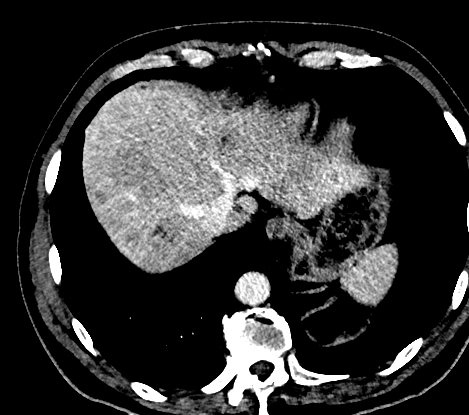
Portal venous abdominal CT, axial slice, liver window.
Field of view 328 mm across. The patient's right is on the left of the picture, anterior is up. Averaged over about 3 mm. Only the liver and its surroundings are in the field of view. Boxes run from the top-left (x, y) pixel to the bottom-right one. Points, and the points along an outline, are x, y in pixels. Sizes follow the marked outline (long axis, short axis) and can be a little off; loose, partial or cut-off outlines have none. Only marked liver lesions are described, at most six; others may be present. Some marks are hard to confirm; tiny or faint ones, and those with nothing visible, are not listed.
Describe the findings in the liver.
Four marked liver lesions are seen on this slice. (1) Mildly hypoattenuating lesion mostly in the right hepatic lobe, at (128, 166). (2) Slightly hypoattenuating focal lesion mainly in the right lobe, at (168, 231). (3) Hypoattenuating lesion, 0.9 x 0.7 cm, in the right hepatic lobe, outline 97,192 101,192 105,195 104,201 100,202 95,198 95,193. (4) 0.7 cm hypoattenuating lesion in the left hepatic lobe, within (220, 137) to (229, 145). Lesions 3 and 4 are too small to characterize.
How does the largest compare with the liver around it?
Lesion 1 is hypoattenuating to the liver parenchyma by about 15 HU (90 versus 105 HU).